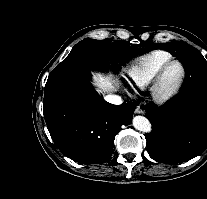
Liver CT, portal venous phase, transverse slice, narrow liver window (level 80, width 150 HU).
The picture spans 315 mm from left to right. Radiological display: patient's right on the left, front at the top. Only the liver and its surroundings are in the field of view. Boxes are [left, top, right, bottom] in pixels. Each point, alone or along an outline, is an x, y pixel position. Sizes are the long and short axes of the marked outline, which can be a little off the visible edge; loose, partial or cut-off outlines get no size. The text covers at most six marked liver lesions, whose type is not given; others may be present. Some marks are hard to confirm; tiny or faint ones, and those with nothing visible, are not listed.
There is a hypoattenuating lesion in the left hepatic lobe. This slice passes near its upper end. It measures about 85 HU against about 110 HU in the liver around it. Position: (115, 82).